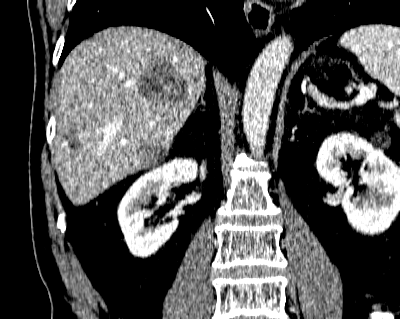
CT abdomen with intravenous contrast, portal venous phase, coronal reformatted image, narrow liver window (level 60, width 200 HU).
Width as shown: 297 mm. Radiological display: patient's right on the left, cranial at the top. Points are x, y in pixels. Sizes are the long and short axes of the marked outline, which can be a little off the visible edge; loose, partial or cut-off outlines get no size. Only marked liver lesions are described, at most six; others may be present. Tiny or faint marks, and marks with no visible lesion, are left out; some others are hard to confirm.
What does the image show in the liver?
Three marked liver lesions are seen on this plane. (1) 39 x 32 mm hypoattenuating, poorly enhancing mass lesion in the right hepatic lobe, at (160, 81). (2) Oval poorly enhancing, hypoattenuating focal lesion in the right hepatic lobe, subcapsular, at (149, 154). Only its margin lies in this plane. (3) Hypoattenuating, poorly enhancing focal lesion, 16 x 10 mm, in the right lobe, at (74, 144).
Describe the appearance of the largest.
Lesion 1 is hypoattenuating to the liver parenchyma by about 40 HU (45 versus 85 HU).